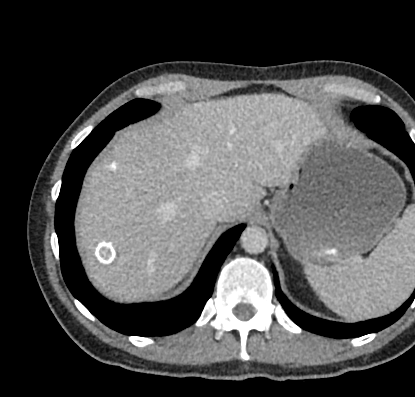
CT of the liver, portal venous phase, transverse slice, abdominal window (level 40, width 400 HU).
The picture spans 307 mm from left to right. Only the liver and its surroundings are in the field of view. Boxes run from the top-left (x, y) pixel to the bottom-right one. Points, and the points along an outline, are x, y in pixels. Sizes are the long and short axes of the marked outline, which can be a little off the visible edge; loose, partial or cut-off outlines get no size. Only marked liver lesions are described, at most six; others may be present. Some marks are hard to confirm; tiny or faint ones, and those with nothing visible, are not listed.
This slice shows two marked liver lesions. (1) Rounded hyperattenuating focal lesion, 1.5 x 1.5 cm, in the right hepatic lobe, toward the back, within (94, 244) to (113, 263). (2) Hyperattenuating lesion in the right hepatic lobe, at (112, 167). It is larger on the slices below. Lesion 1 is hyperattenuating to the liver parenchyma by about 45 HU (140 versus 95 HU).